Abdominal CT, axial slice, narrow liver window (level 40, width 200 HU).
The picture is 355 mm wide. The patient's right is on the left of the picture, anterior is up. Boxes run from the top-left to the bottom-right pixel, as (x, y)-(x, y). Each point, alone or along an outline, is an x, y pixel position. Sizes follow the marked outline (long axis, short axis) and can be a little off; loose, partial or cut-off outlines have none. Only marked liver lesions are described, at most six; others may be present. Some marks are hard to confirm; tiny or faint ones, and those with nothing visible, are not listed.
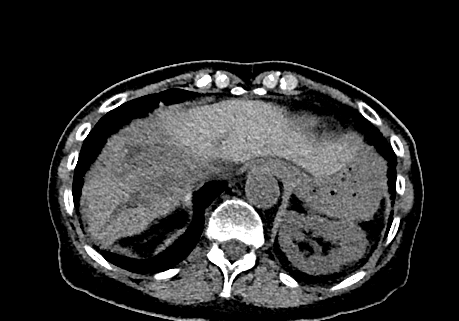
Findings: Mass mainly in the right lobe. It could be a cluster of lesions or two adjacent lesions that have merged. Location on the image: (152, 161).
Conclusion: Mass mainly in the right lobe.